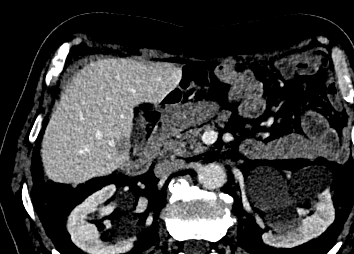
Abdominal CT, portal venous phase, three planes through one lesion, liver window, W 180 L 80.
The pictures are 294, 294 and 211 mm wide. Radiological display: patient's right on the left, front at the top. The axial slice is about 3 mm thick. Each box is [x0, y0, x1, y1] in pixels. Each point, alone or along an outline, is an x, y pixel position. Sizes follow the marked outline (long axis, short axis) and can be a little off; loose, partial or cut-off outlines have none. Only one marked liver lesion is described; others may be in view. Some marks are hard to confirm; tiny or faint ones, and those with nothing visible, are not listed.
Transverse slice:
There is a rounded hypoattenuating lesion in the right liver lobe, measuring about 14 x 12 mm. Its attenuation is about 70 HU; the adjacent liver is about 100 HU. Its outline runs through 123,137 127,139 128,148 120,153 116,150 115,144 116,141.
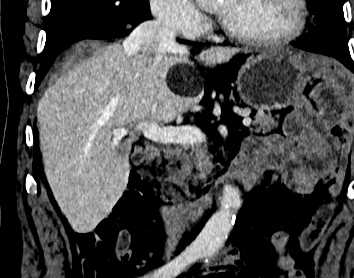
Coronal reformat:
It lies at (121, 152).
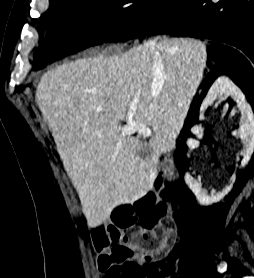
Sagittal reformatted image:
13 x 10 mm. Outline: 144,146 151,148 152,153 149,157 141,158 138,156 137,152 139,149.
IMPRESSION: Rounded hypoattenuating lesion in the right liver lobe.